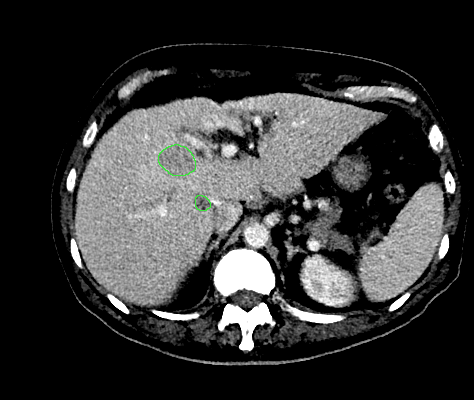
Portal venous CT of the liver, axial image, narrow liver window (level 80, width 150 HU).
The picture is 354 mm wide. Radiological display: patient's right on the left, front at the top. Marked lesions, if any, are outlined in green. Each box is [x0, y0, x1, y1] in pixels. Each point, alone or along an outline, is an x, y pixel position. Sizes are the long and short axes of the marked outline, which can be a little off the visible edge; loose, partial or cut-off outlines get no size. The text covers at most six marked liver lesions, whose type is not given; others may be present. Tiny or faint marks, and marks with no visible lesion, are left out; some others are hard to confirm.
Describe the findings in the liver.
Two focal liver lesions are marked on this slice. (1) Mildly hypoattenuating focal lesion, 28 x 22 mm, in the liver, at (177, 160). (2) Rounded hypoattenuating lesion, 12 x 10 mm, in the liver, at (202, 203).
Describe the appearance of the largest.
Lesion 1 is hypoattenuating to the liver parenchyma by about 15 HU (90 versus 105 HU).